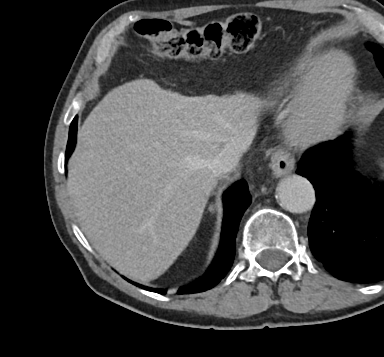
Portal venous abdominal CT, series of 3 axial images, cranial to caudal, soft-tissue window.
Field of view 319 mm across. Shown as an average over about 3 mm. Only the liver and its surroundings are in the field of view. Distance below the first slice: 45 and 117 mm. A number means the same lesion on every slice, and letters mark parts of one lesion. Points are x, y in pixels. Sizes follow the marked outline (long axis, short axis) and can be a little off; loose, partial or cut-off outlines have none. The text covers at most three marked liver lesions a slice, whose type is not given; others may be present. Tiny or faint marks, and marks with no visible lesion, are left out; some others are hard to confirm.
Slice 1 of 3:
No focal liver lesion is marked on this slice. The liver measures about 80 HU.
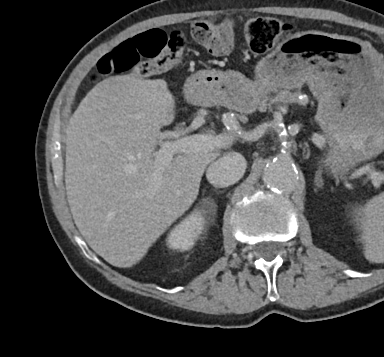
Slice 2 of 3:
No focal liver lesion is marked on this slice. Liver attenuation is about 75 HU.
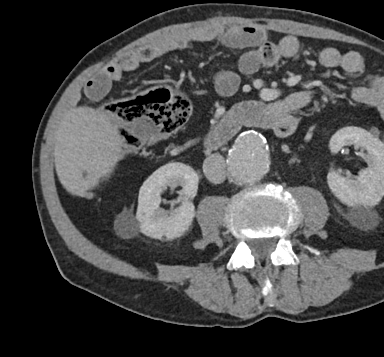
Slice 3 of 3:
(1) A hypoattenuating lesion is seen in the right lobe; it measures about 7 x 5 mm on this slice. At this size it is too small to characterize. Position: (84, 174).
Summary: One liver lesion is marked in the scan in the right lobe.